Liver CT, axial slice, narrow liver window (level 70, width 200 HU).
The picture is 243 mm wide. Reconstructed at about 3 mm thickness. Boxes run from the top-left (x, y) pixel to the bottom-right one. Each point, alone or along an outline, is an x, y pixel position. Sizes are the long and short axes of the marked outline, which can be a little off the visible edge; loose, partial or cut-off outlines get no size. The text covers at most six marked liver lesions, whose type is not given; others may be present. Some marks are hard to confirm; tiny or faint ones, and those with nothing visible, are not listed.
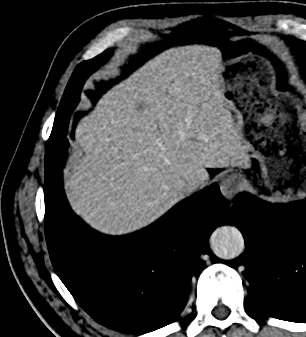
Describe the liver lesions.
A rounded hypoattenuating focal lesion is seen in the liver; it measures about 10 by 8 mm on this slice.
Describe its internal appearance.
It measures about 60 HU against about 85 HU in the liver around it.
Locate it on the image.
Its edge follows 141,101 146,104 146,107 142,111 139,111 135,108 135,105 137,102.